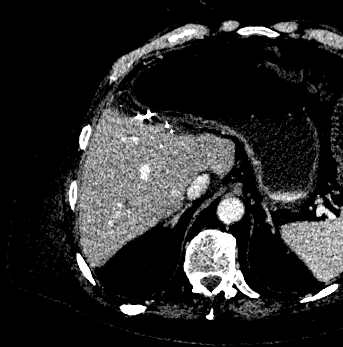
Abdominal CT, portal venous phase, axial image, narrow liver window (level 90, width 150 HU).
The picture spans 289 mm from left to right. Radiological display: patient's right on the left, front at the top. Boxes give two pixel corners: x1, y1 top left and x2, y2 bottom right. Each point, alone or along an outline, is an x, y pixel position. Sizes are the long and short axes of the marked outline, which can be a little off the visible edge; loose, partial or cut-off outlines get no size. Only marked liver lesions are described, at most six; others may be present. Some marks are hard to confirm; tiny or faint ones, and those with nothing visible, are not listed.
No focal liver lesion is marked on this slice. The liver measures about 100 HU.